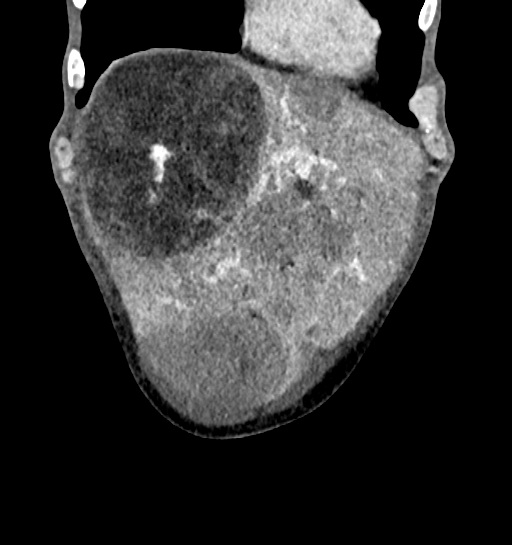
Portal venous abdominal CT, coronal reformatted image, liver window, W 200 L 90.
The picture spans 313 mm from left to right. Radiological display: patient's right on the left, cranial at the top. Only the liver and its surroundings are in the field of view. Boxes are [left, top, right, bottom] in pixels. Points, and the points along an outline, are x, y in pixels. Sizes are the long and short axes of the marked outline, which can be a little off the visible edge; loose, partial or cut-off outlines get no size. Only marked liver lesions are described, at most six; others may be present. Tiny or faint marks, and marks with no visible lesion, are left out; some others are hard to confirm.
{"findings": "There are seven marked areas on this plane; they are parts of five liver lesions. (1a) Large hypoattenuating part, in the liver, subcapsular, at (174, 141). (2a) Large hypoattenuating part mainly in the left lobe, at (220, 363). (1b) Large lobulated hypoattenuating part, in the left liver lobe, at (283, 226). (3) 3.6 x 2.6 cm ovoid hypoattenuating mass in the left liver lobe, outline 304,72 311,72 312,74 319,75 320,77 329,80 338,88 341,98 341,107 339,114 332,122 322,122 321,120 314,120 313,118 307,117 291,99 288,91 289,83 296,75 303,74. (2b) Part in the left lobe, at (278, 304). (4) Mildly hypoattenuating lesion, in the left lobe, at (270, 77).", "appearance": "Part 1a measures about 40 HU against about 105 HU in the liver around it. It enhances only in part, measuring from about 20 to 80 HU.", "impression": "Multiple liver lesions."}